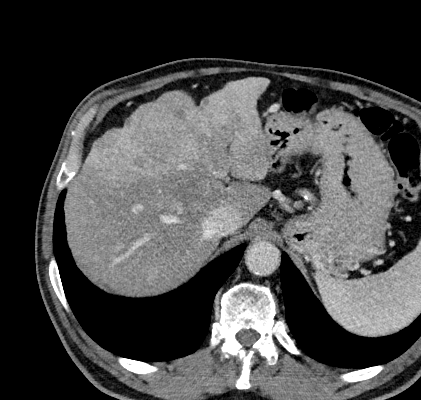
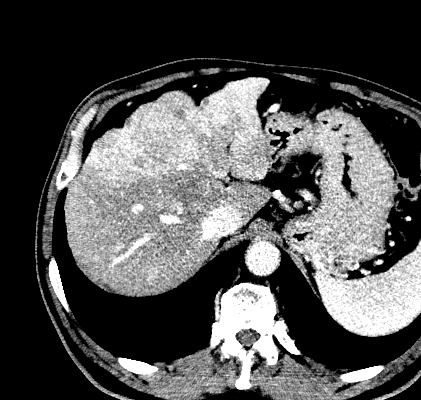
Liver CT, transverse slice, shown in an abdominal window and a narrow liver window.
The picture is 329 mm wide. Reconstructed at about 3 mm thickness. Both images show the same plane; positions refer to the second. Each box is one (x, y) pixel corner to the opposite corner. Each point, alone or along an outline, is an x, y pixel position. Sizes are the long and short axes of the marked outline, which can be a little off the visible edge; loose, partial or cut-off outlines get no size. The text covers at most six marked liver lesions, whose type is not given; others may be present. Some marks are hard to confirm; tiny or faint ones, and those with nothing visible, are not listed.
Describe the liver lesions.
Two marked liver lesions are seen on this slice. (1) Large lesion in the liver, at (159, 136). (2) Focal lesion, in the right hepatic lobe, anteriorly, subcapsular, at (108, 140).
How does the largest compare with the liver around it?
Lesion 1's outline is notched, as when neighboring lesions touch.